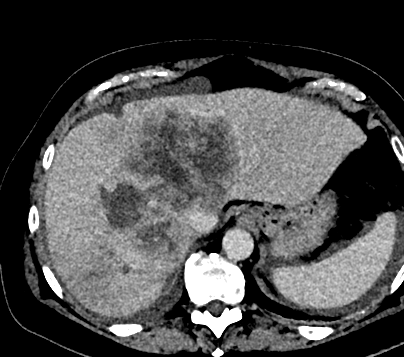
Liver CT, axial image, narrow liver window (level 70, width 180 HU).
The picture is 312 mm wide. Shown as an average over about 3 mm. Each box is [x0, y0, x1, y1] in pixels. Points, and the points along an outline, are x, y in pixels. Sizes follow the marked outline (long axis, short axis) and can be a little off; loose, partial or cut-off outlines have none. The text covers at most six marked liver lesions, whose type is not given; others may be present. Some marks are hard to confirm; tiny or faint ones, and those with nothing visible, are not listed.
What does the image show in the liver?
This slice shows a lobulated hypoattenuating mass in the liver, about 12.3 x 8.5 cm overall.
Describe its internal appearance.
It measures about 50 HU against about 90 HU in the liver around it. It is heterogeneous, ranging from about 20 to 75 HU. Its outline is notched, as when neighboring lesions touch.
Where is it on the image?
Its bounding box is [99, 108, 238, 261].